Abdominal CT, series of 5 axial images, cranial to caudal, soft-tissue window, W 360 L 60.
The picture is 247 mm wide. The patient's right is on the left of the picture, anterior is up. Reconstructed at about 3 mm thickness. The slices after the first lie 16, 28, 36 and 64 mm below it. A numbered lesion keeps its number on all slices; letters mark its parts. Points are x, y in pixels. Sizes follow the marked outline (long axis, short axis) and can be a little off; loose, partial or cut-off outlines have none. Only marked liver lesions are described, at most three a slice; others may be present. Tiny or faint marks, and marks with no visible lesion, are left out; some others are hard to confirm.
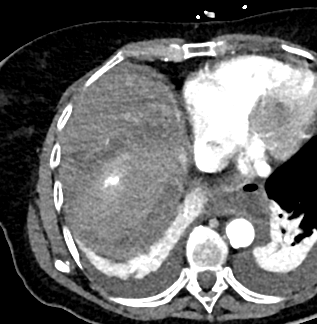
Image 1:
(1) This slice shows a large heterogeneous lesion mainly in the right lobe. Its attenuation is heterogeneous, from about 35 to 125 HU. Location on the image: (123, 194).
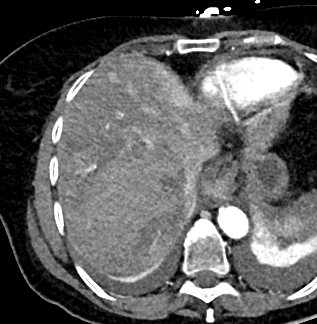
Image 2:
(1) There is a large heterogeneous lesion mainly in the right lobe. Its attenuation is heterogeneous, from about 35 to 95 HU. It lies at (121, 197).
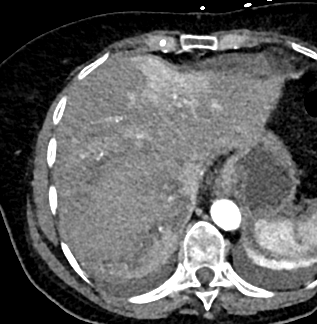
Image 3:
(1) There is a large heterogeneous lesion mostly in the right hepatic lobe. Location on the image: (120, 205).
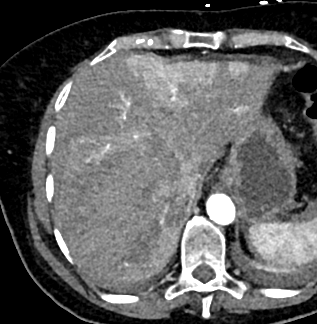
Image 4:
(1) There is a large heterogeneous lesion mostly in the right hepatic lobe. It lies at (122, 206).
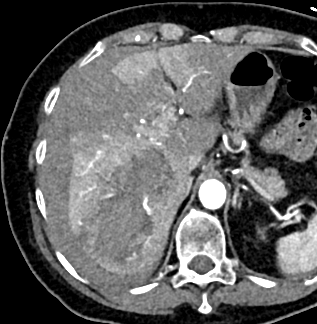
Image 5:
(1) A large lesion is seen mostly in the right hepatic lobe. Its attenuation is heterogeneous, from about 40 to 95 HU. Its outline is notched, as when neighboring lesions touch. Position: (117, 224).
IMPRESSION: One marked liver lesion is seen on these slices in the right lobe.